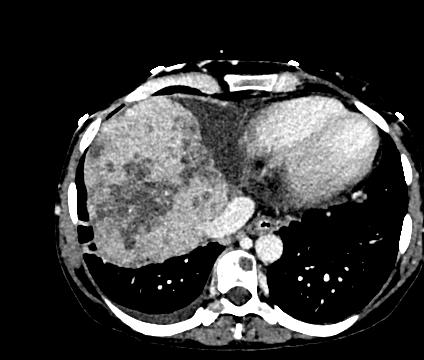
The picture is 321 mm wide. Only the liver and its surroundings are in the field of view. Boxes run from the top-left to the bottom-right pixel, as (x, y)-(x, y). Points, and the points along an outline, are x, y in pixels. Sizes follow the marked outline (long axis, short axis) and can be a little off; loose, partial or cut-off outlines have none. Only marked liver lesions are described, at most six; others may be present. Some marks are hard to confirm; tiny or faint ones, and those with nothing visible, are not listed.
Portal venous abdominal CT, axial image, narrow liver window (level 70, width 180 HU).
On this image: There are at least four marked areas on this slice; they are parts of at least three liver lesions. (1a) Large hypoattenuating part, mainly in the right lobe, at (133, 207). (2) Ovoid poorly enhancing, hypoattenuating lesion, in the right hepatic lobe, at (97, 149). It is larger on the slices below. (3) Hypoattenuating lesion, in the liver, at (198, 202). (1b) 8 by 6 mm hypoattenuating part in the right lobe, outline (107, 163) (111, 163) (113, 165) (113, 170) (110, 172) (106, 169). Part 1a's attenuation is about 60 HU; the adjacent liver is about 100 HU. It enhances only in part, measuring from about 30 to 90 HU. It may consist of adjoining lesions.
Conclusion: Multiple liver lesions. All are hypoattenuating to the liver.